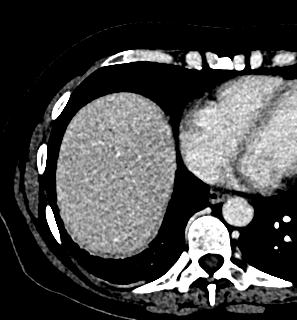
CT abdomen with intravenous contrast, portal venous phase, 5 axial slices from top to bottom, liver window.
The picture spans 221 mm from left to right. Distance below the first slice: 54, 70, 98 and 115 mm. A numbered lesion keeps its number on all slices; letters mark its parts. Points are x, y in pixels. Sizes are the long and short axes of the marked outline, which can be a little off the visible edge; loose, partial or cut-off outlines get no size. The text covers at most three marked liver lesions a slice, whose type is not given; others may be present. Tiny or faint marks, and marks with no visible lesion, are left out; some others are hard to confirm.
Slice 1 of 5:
No liver lesion is outlined on this slice. The liver measures about 105 HU.
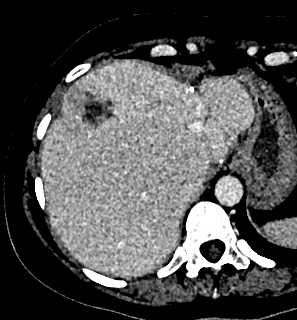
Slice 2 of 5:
(1) There is a hypoattenuating mass in the right liver lobe, anteriorly. It is larger on the slices below. It is hypoattenuating to the liver parenchyma by about 50 HU (60 versus 110 HU). It enhances only in part, measuring from about 25 to 95 HU. Location on the image: (94, 111).
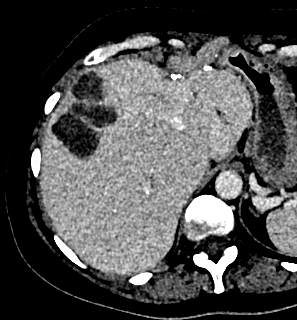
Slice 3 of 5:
(1) This slice shows a hypoattenuating mass lesion in the right liver lobe, about 6.4 x 3.9 cm overall. It is hypoattenuating to the liver parenchyma by about 75 HU (35 versus 110 HU). It is partially enhancing, ranging from about 15 to 80 HU.
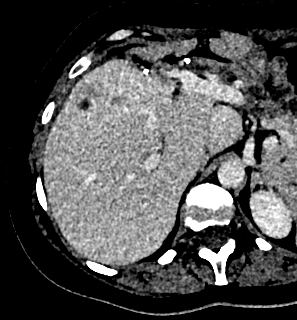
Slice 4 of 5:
(1) Hypoattenuating focal lesion in the right hepatic lobe, toward the front. It is larger on the slices above. Position: (85, 104).
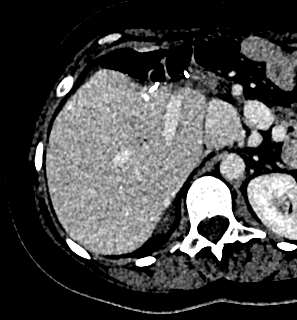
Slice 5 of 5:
No marked lesion here. Liver attenuation is about 110 HU.
Impression: One marked liver lesion is seen on these slices in the right lobe.